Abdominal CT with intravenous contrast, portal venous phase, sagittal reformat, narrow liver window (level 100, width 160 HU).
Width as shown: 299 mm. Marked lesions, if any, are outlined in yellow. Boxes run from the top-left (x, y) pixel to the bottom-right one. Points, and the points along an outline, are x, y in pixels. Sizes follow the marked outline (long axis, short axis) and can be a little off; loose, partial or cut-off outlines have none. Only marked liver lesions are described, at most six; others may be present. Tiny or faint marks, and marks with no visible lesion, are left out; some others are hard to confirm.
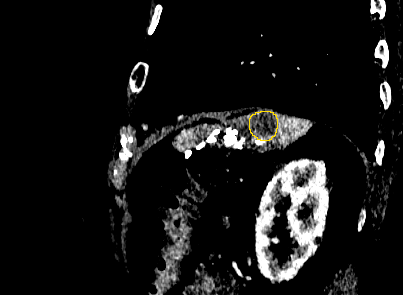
There is a rounded lesion in the liver, measuring about 2.2 x 2.1 cm.